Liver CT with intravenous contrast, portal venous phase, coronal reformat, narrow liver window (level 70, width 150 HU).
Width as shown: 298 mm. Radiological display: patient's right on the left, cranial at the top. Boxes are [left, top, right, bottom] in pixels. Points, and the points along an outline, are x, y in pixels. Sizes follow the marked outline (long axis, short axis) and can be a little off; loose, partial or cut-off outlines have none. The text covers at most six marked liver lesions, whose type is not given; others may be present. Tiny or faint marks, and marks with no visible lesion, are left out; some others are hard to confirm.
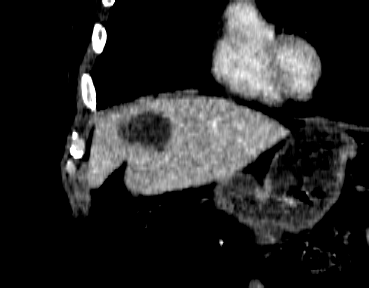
Description: There is an ovoid hypoattenuating lesion in the liver, measuring about 44 by 34 mm. It measures about 20 HU against about 85 HU in the liver around it. It lies within [118, 111, 171, 150].
IMPRESSION: Ovoid hypoattenuating lesion in the liver, up to 4.4 cm here.